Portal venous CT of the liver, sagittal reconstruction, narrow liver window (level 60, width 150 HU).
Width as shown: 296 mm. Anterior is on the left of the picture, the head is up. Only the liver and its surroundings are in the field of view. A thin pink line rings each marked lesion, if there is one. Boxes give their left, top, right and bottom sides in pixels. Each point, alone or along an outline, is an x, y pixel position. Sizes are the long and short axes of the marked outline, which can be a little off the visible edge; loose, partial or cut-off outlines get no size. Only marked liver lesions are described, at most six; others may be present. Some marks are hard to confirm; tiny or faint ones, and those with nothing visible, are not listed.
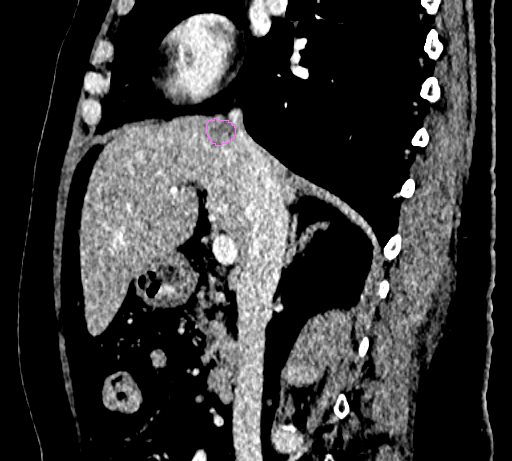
Description: This plane shows a hypoattenuating lesion in the liver, about 17 x 15 mm. Its attenuation is about 60 HU; the adjacent liver is about 85 HU.
Summary: Hypoattenuating lesion in the liver, 1.7 cm on this plane.